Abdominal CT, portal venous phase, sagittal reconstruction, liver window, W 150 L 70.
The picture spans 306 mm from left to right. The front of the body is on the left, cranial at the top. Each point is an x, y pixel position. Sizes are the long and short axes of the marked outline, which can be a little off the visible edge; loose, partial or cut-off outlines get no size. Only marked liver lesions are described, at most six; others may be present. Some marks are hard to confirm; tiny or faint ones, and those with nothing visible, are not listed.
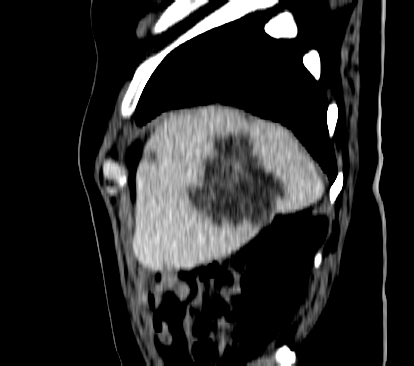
Two marked liver lesions are seen on this plane. (1) 75 x 66 mm poorly enhancing, hypoattenuating mass lesion in the right hepatic lobe, at (234, 188). (2) 9 x 7 mm hypoattenuating lesion in the right hepatic lobe, anteriorly, at (152, 158). At this size, lesion 2 is too small to characterize. Lesion 1's attenuation is about 35 HU; the adjacent liver is about 95 HU.